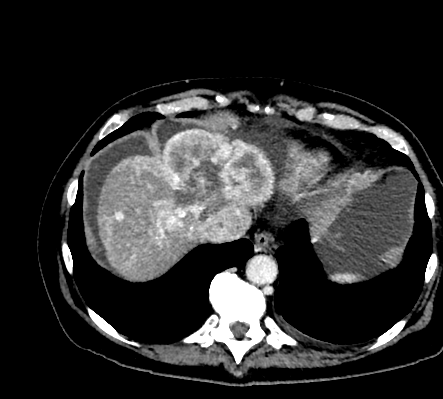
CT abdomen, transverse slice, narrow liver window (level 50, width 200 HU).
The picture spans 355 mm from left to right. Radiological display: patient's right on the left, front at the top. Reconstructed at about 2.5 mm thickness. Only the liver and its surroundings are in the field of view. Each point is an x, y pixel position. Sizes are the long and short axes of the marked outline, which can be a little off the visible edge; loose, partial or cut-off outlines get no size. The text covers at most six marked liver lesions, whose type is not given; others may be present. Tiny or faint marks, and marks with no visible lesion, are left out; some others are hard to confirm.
On this image: This slice shows a large heterogeneous lesion mostly in the left hepatic lobe. Its attenuation is heterogeneous, from about 30 to 115 HU. Its outline is notched, as when neighboring lesions touch. Location on the image: (211, 178).
Summary: Large heterogeneous lesion mostly in the left hepatic lobe on this slice.